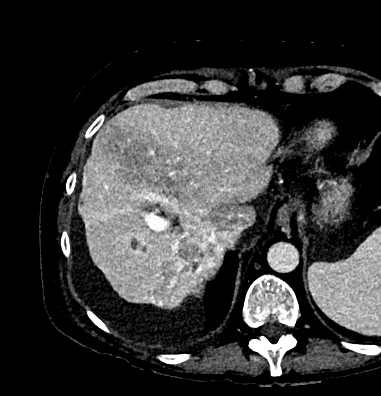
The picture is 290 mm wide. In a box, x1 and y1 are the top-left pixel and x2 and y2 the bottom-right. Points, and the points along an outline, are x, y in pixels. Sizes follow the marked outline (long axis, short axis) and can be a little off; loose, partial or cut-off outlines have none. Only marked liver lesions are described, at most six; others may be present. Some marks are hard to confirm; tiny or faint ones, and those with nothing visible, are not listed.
CT of the liver with intravenous contrast, portal venous phase, axial slice, liver window, W 200 L 100.
FINDINGS: At least three marked liver lesions are seen on this slice. (1) Large hypoattenuating mass, mostly in the right hepatic lobe, at (139, 161). (2) Hypoattenuating lesion in the right hepatic lobe, posteriorly, at (197, 251). (3) 8 mm hypoattenuating focal lesion in the right hepatic lobe, within x1=130 y1=238 x2=139 y2=248. At this size, lesion 3 is too small to characterize. Lesion 1's attenuation is about 105 HU; the adjacent liver is about 125 HU.
IMPRESSION: Multiple liver lesions in the right lobe. All are hypoattenuating to the liver.